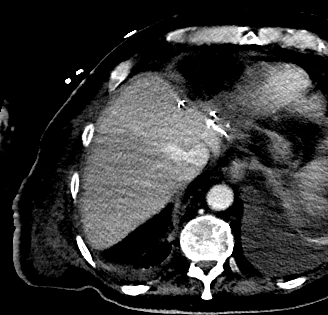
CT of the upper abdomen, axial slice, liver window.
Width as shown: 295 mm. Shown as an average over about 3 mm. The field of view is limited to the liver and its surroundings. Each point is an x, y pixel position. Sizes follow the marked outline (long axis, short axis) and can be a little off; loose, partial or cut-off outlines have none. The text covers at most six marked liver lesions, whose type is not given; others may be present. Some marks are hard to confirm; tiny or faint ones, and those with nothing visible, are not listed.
No liver lesion is outlined on this slice.